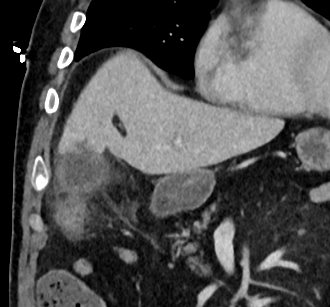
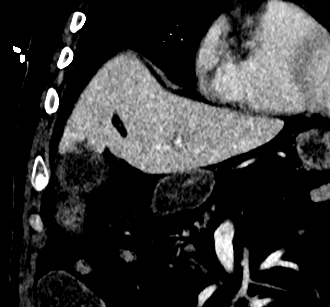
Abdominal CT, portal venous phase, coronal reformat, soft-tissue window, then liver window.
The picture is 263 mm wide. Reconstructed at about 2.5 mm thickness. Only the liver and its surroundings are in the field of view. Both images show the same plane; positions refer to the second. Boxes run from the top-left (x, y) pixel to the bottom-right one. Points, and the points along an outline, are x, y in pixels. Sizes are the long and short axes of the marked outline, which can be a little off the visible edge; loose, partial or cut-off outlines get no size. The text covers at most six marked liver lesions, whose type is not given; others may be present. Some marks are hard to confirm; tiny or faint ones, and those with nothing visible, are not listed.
On this image: This plane shows a poorly enhancing, hypoattenuating lesion in the right liver lobe. Its attenuation is about 50 HU; the adjacent liver is about 105 HU. Location on the image: (81, 142).
Conclusion: Poorly enhancing, hypoattenuating lesion in the right liver lobe on this plane.